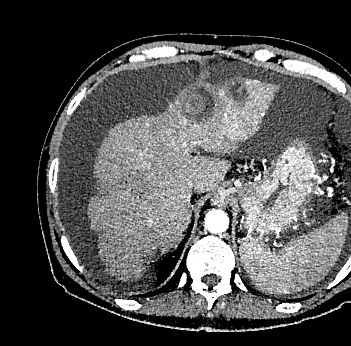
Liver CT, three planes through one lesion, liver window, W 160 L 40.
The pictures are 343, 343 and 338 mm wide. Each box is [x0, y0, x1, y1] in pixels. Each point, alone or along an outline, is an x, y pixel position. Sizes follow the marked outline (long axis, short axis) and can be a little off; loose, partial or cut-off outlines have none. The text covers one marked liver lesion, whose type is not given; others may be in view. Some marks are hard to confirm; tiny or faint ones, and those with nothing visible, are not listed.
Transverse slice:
A hypoattenuating mass is seen in the left lobe; it measures about 37 by 36 mm on this slice. Its attenuation is about 30 HU; the adjacent liver is about 55 HU. Outline: 193,86 204,87 212,94 214,99 214,106 212,115 204,121 197,122 192,119 187,118 182,114 181,111 179,101 180,96 187,88.
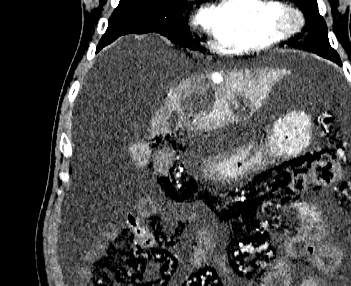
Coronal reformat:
Location on the image: (197, 96).
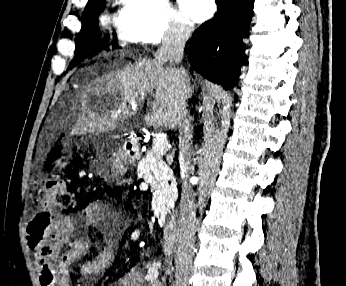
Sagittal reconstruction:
40 by 36 mm. Its outline runs through 103,77 114,78 117,81 122,94 122,99 118,107 116,110 112,111 108,116 98,116 97,114 90,111 86,105 85,100 86,92 88,90 90,84 93,81 96,80 97,78 102,78.
Impression: Hypoattenuating mass in the left lobe.